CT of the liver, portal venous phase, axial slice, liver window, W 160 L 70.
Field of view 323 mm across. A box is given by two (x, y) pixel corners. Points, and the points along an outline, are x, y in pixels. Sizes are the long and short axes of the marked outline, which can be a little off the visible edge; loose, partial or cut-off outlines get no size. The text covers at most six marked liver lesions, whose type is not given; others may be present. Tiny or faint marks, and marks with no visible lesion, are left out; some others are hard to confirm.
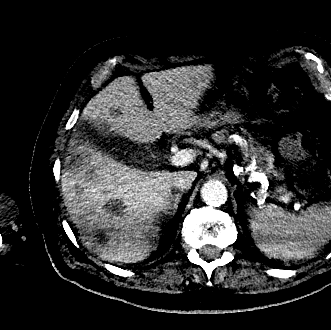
Description: This slice shows at least six marked areas, which belong to at least four liver lesions. (1) Round hypoattenuating focal lesion, 2.7 x 2.2 cm, in the right lobe, outline (74, 147) (79, 151) (88, 153) (89, 155) (87, 159) (87, 163) (82, 168) (68, 169) (65, 167) (65, 163) (70, 150). (2a) Oval hypoattenuating part in the right liver lobe, posteriorly, at (100, 237). It is larger on the slices above. (2b) Poorly enhancing, hypoattenuating part, in the right lobe, at (114, 207). It is larger on the slices above. (3) 1.3 x 1.1 cm poorly enhancing, hypoattenuating focal lesion in the right hepatic lobe, toward the front, outline (111, 107) (118, 107) (121, 111) (121, 114) (115, 117) (112, 116) (109, 112). (2c) Hypoattenuating part in the right liver lobe, toward the back, at (152, 239). This slice passes near its lower end. (4) Hypoattenuating lesion, in the right hepatic lobe, at (104, 126). This slice passes near its lower end. Lesion 1 measures about 45 HU against about 75 HU in the liver around it.
IMPRESSION: Multiple liver lesions in the right lobe, up to 2.7 cm here. All are hypoattenuating to the liver.